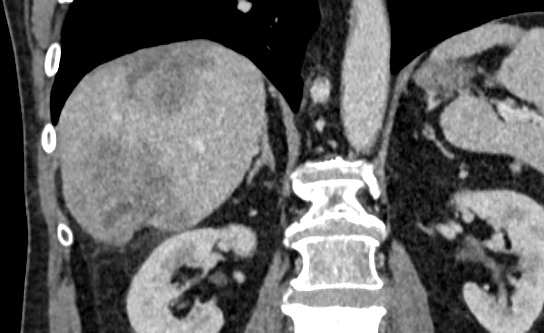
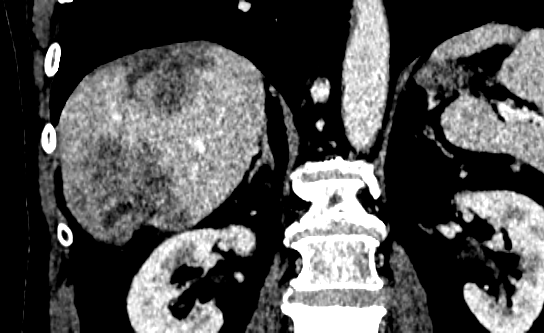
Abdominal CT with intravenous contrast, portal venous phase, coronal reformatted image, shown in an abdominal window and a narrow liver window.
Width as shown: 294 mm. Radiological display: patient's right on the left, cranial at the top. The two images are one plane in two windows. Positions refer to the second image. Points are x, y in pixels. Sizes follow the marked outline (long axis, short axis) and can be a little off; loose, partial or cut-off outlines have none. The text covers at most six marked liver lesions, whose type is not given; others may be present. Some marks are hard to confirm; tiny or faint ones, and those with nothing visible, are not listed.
- Findings: This plane shows two marked liver lesions. (1) 6.9 x 5.7 cm hypoattenuating mass lesion in the right lobe, abutting the liver capsule, at (119, 188). (2) Poorly enhancing, hypoattenuating mass lesion in the right lobe, subcapsular, at (171, 69).
- Appearance: Lesion 1 measures about 65 HU against about 100 HU in the liver around it. It enhances only in part, measuring from about 35 to 90 HU.
- Impression: Two liver lesions in the right lobe on this plane.